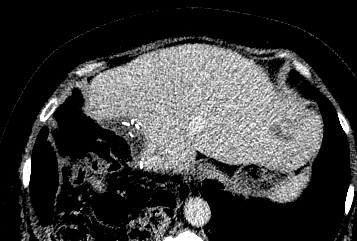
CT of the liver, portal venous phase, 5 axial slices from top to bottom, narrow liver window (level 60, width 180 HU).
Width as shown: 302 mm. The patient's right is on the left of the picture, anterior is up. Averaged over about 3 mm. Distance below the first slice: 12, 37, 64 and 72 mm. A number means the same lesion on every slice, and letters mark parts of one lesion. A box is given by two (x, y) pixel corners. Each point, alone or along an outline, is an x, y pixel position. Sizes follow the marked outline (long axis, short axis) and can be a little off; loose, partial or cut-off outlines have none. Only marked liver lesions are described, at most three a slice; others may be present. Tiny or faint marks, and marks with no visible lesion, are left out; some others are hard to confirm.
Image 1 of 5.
(1) A hypoattenuating lesion is seen in the liver; it measures about 20 x 20 mm on this slice. It is hypoattenuating to the liver parenchyma by about 25 HU (65 versus 90 HU). Location on the image: (271, 117)-(294, 140).
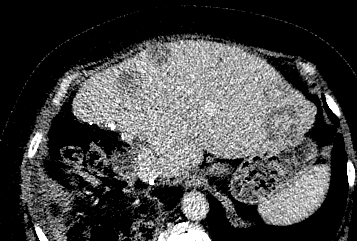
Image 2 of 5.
At least three marked liver lesions are seen on this slice. (1) Round hypoattenuating mass lesion, 35 x 34 mm, in the liver, within (265, 106)-(299, 142). (2) Round hypoattenuating focal lesion, 24 x 22 mm, in the liver, within (116, 69)-(141, 95). (3) 20 x 19 mm rounded poorly enhancing, hypoattenuating lesion in the liver, within (148, 43)-(170, 65). Lesion 1 measures about 60 HU against about 80 HU in the liver around it.
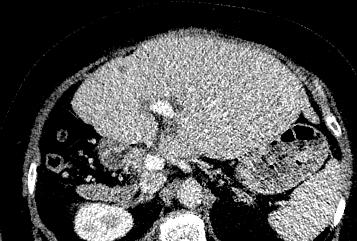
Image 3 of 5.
(4) This slice shows a hypoattenuating lesion in the liver. It lies at (121, 69).
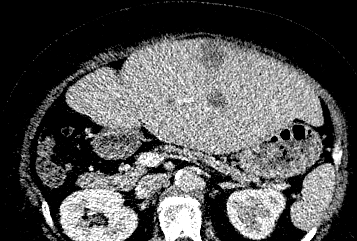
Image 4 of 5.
Two focal liver lesions are marked on this slice. (5) Round poorly enhancing, hypoattenuating lesion, 25 x 23 mm, in the liver, within (199, 41)-(225, 68). (6) 17 x 15 mm round hypoattenuating, poorly enhancing lesion in the liver, within (207, 92)-(226, 108). Lesion 5's attenuation is about 55 HU; the adjacent liver is about 85 HU.
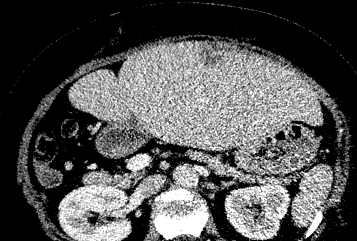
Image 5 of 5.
(5) Poorly enhancing, hypoattenuating lesion in the liver, about 23 x 21 mm. It is hypoattenuating to the liver parenchyma by about 35 HU (55 versus 90 HU). Its bounding box is (199, 42)-(223, 66).
IMPRESSION: Six marked liver lesions are seen on these slices. The largest has a longest axial diameter of 35 mm over all slices, spans 37 mm from top to bottom and holds about 15 mL.